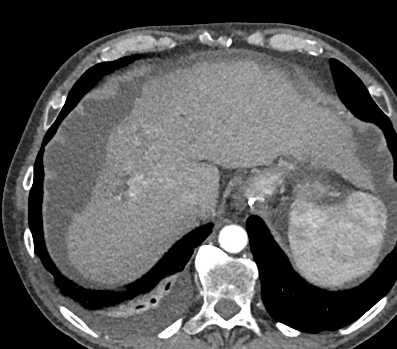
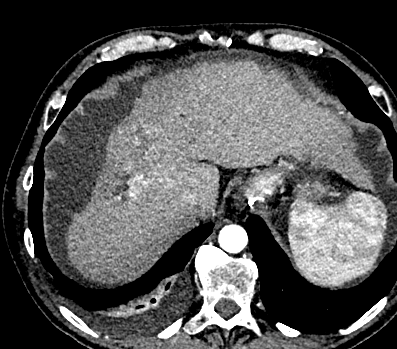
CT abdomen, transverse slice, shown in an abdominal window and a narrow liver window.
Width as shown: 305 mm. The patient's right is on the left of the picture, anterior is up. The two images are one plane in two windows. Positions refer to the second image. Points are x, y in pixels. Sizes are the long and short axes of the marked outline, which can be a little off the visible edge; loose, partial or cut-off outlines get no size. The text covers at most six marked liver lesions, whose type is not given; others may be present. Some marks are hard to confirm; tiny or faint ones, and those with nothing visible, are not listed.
A faintly hypoattenuating lesion is seen in the right hepatic lobe. Its attenuation is about 50 HU; the adjacent liver is about 65 HU. Its attenuation is heterogeneous, from about 15 to 85 HU. Position: (114, 183).